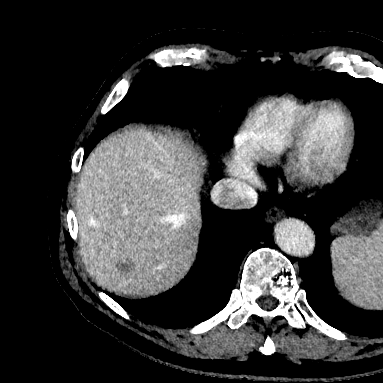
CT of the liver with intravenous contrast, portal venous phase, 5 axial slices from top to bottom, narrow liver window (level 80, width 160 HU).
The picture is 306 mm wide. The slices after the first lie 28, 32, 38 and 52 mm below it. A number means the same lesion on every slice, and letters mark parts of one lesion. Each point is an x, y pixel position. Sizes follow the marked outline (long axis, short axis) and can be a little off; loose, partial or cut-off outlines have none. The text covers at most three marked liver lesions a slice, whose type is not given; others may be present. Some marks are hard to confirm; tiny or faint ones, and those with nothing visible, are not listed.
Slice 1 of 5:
(1) A hypoattenuating focal lesion is seen in the right liver lobe, posteriorly; it measures about 14 by 10 mm on this slice. Its attenuation is about 70 HU; the adjacent liver is about 100 HU. Location on the image: (124, 266).
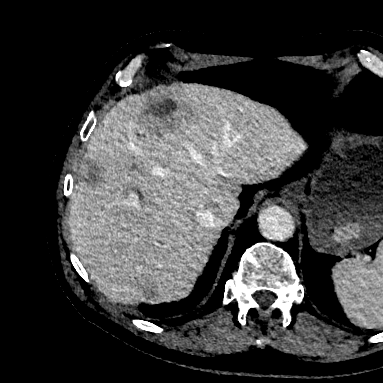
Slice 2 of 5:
Two focal liver lesions are marked on this slice. (2) 33 by 28 mm hypoattenuating lesion in the liver, at (163, 115). (3) Hypoattenuating focal lesion, 23 by 19 mm, in the right hepatic lobe, at (94, 174). Lesion 2's attenuation is about 70 HU; the adjacent liver is about 95 HU.
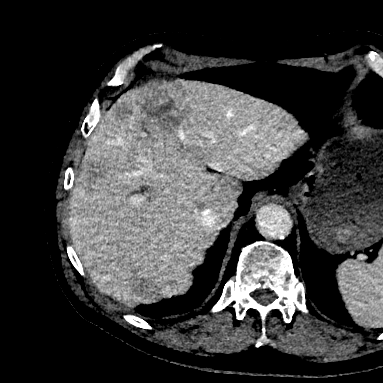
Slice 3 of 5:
This slice shows at least three marked liver lesions. (2) Hypoattenuating mass lesion, in the liver, at (159, 115). (3) Hypoattenuating lesion, in the right lobe, at (95, 172). (4) Hypoattenuating lesion, 14 by 14 mm, in the right liver lobe, toward the front, at (122, 111). Lesion 2's attenuation is about 70 HU; the adjacent liver is about 90 HU.
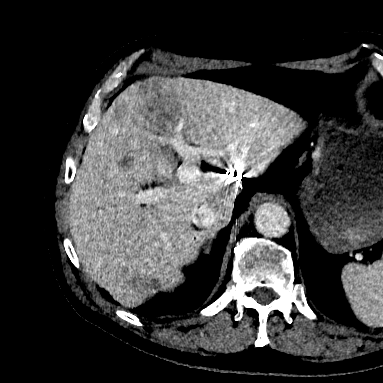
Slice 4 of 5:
This slice shows four marked liver lesions. (2) Hypoattenuating lesion, in the liver, at (161, 116). (5) Hypoattenuating focal lesion, in the right liver lobe, toward the back, at (138, 281). (4) Faintly hypoattenuating focal lesion, in the right hepatic lobe, anteriorly, at (120, 111). Lesion 2 is hypoattenuating to the liver parenchyma by about 20 HU (70 versus 90 HU).
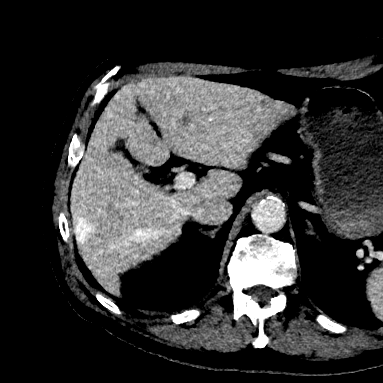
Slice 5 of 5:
(6) This slice shows a hyperattenuating lesion in the right liver lobe. It is hyperattenuating to the liver parenchyma by about 50 HU (150 versus 100 HU). It lies at (84, 229).
Summary: The scan holds seven marked liver lesions.